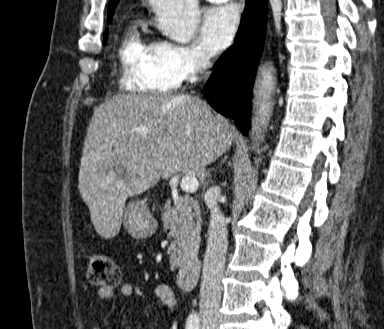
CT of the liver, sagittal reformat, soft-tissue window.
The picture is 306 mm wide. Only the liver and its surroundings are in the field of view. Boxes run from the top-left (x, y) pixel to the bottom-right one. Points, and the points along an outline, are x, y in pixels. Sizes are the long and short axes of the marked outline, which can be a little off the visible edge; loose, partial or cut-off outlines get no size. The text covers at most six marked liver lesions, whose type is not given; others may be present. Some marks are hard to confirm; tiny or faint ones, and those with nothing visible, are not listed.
A lobulated heterogeneous lesion is seen in the left hepatic lobe. It is heterogeneous, ranging from about 10 to 115 HU. It may consist of adjoining lesions. It lies at (117, 174).